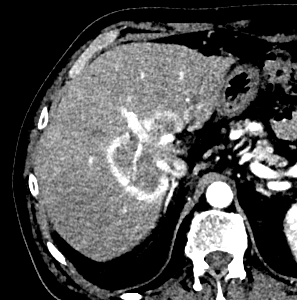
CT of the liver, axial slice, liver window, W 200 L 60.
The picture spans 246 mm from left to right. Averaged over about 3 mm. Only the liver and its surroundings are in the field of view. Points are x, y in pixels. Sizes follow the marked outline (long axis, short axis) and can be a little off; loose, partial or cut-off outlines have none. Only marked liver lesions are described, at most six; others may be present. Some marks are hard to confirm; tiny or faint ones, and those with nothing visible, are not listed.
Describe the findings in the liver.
This slice shows two marked areas that join into one lesion outside it. (1a) Part mainly in the right lobe, at (140, 161). (1b) Hypoattenuating part, in the liver, at (167, 126).
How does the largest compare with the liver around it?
Part 1a is heterogeneous, ranging from about 50 to 125 HU.